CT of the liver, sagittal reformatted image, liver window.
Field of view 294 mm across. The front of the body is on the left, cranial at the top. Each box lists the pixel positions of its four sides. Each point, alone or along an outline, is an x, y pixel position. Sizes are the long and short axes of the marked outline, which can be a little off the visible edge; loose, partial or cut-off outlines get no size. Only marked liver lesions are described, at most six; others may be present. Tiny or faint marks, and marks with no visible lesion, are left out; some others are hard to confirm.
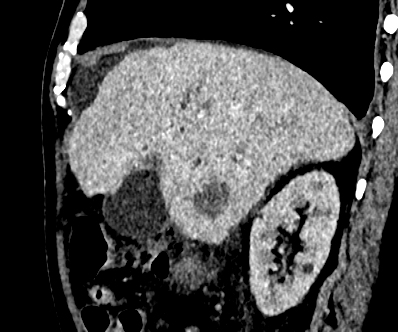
Description: This plane shows a round hypoattenuating lesion mainly in the right lobe, about 30 by 25 mm. It is hypoattenuating to the liver parenchyma by about 45 HU (40 versus 85 HU). Location on the image: left=192, top=180, right=229, bottom=218.
Summary: Round hypoattenuating lesion, 3.0 cm, mainly in the right lobe.